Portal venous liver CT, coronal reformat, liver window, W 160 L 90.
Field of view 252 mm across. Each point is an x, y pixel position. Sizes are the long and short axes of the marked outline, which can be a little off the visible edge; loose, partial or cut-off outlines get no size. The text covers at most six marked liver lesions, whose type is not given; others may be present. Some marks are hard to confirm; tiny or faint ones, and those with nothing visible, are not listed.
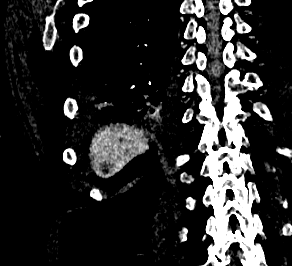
There is a rounded hypoattenuating, poorly enhancing focal lesion in the right liver lobe, measuring about 13 by 12 mm. Its attenuation is about 50 HU; the adjacent liver is about 100 HU. It lies at (106, 167).